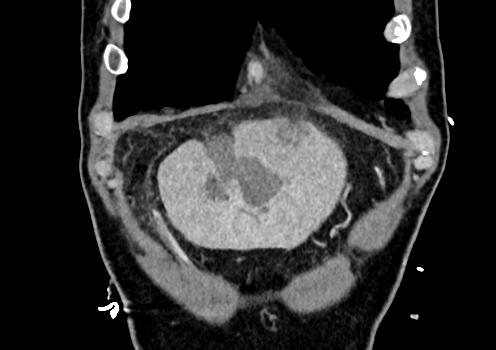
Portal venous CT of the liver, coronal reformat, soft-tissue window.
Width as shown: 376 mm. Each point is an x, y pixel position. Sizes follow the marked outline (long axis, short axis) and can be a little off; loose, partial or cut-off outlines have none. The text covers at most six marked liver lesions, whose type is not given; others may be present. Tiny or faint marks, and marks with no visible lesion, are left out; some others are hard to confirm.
This plane shows two marked liver lesions. (1) Large hypoattenuating lesion, in the left hepatic lobe, at (257, 184). (2) 26 x 25 mm rounded hypoattenuating lesion in the left hepatic lobe, abutting the liver capsule, at (291, 130). Lesion 1 is hypoattenuating to the liver parenchyma by about 60 HU (50 versus 110 HU). It enhances only in part, measuring from about 25 to 90 HU. It could be a cluster of lesions or two adjacent lesions that have merged. Its margin is well defined.